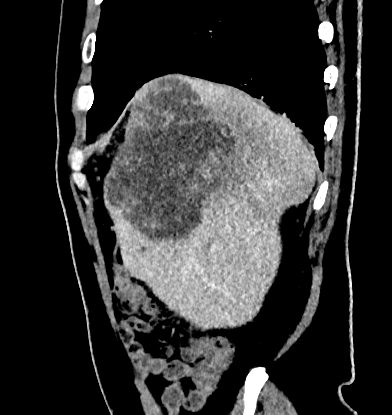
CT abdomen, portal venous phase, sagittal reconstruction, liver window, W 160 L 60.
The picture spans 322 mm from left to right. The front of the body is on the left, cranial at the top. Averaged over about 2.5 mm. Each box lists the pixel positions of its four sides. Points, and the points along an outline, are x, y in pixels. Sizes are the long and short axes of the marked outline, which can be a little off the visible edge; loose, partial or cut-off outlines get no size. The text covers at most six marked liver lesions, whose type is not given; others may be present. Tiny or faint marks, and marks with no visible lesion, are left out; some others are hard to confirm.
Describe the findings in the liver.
There is a large hypoattenuating, poorly enhancing mass in the right liver lobe.
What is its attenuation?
Its attenuation is about 40 HU; the adjacent liver is about 80 HU.
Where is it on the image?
It lies at (175, 156).